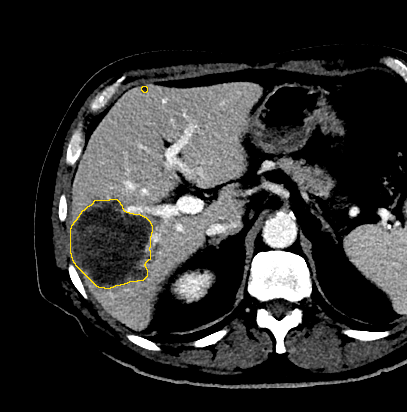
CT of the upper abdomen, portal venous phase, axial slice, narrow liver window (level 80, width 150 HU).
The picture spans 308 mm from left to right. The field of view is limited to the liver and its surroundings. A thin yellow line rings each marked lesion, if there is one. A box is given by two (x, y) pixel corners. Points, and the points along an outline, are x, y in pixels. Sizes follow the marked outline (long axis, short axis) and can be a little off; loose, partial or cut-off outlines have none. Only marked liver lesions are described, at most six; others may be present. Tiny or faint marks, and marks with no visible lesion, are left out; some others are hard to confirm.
Description: This slice shows two marked liver lesions. (1) Round hypoattenuating mass, 6.9 x 6.4 cm, in the right liver lobe, at (110, 246). (2) 0.4 cm hypoattenuating lesion in the right lobe, toward the front, at (144, 89). Lesion 2 is too small to characterize. Lesion 1 measures about 30 HU against about 85 HU in the liver around it.
Impression: Two liver lesions in the right lobe, the largest 6.9 cm on this slice.